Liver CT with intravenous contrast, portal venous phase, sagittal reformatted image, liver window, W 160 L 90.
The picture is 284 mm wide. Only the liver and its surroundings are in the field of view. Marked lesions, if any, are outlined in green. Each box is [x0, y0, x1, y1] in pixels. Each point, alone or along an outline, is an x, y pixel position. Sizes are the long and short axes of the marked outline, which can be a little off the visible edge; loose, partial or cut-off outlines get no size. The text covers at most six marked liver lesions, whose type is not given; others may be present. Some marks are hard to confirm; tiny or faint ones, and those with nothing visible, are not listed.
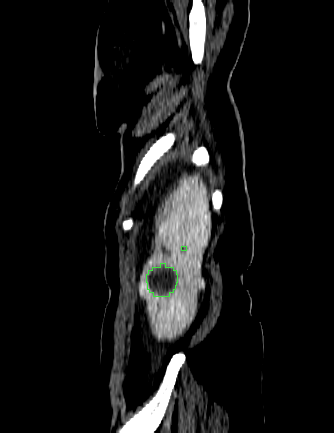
Findings: This plane shows two marked liver lesions. (1) Rounded poorly enhancing, hypoattenuating focal lesion, 2.8 x 2.5 cm, in the right lobe, at (161, 281). (2) 0.4 cm hypoattenuating lesion in the right liver lobe, at (183, 248). Lesion 2 is too small to characterize. Lesion 1 is hypoattenuating to the liver parenchyma by about 70 HU (35 versus 105 HU).
Summary: Multiple liver lesions in the right lobe, up to 2.8 cm here.